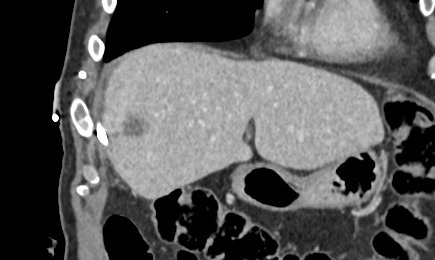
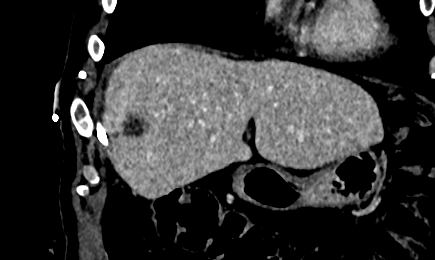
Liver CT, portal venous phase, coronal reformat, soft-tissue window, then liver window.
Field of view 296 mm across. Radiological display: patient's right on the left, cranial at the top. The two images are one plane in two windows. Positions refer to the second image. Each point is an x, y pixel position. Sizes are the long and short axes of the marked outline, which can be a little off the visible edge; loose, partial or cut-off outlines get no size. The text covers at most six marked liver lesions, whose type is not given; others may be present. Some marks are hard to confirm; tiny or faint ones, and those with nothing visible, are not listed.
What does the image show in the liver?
This plane shows a poorly enhancing, hypoattenuating lesion in the liver, about 1.8 x 1.7 cm.
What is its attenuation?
It measures about 35 HU against about 110 HU in the liver around it.